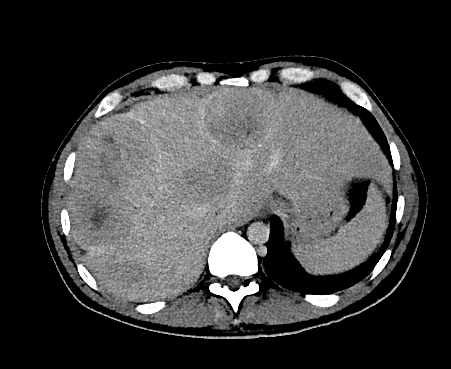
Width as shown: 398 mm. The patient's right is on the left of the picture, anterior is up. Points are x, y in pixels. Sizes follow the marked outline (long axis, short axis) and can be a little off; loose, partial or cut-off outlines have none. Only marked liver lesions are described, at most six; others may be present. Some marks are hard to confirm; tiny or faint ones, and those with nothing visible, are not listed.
CT of the liver, transverse slice, liver window, W 180 L 70.
Description: This slice shows at least three marked areas, which belong to at least two liver lesions. (1a) Ovoid heterogeneous part, 123 x 70 mm, mainly in the right lobe, at (115, 183). (2) Round mildly hypoattenuating mass lesion, 54 x 53 mm, in the left liver lobe, at (237, 120). (1b) 53 x 37 mm ovoid faintly hypoattenuating part in the liver, at (211, 178).
Impression: Multiple liver lesions in both lobes, up to 12.3 cm here.